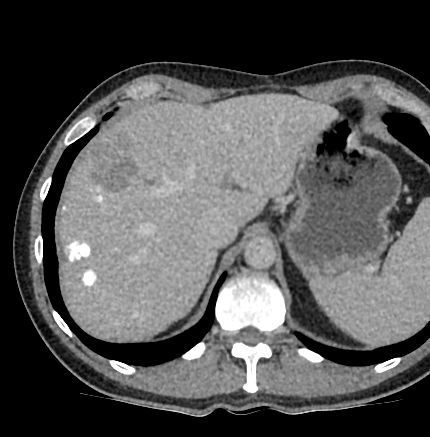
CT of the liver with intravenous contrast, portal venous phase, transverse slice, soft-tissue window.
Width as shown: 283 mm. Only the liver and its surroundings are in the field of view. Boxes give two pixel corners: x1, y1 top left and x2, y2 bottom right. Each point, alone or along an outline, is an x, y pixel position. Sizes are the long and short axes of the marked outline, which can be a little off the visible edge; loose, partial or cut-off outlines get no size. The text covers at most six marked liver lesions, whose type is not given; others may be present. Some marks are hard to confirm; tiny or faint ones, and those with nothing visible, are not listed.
Three marked liver lesions are seen on this slice. (1) Hypoattenuating mass, 3.9 x 3.1 cm, mainly in the right lobe, within x1=89 y1=133 x2=137 y2=191. (2) Markedly hyperattenuating lesion, 1.6 x 1.1 cm, in the right lobe, within x1=66 y1=242 x2=89 y2=258. (3) 0.9 cm markedly hyperattenuating lesion in the right liver lobe, within x1=82 y1=272 x2=94 y2=285. Lesion 1's attenuation is about 70 HU; the adjacent liver is about 100 HU.